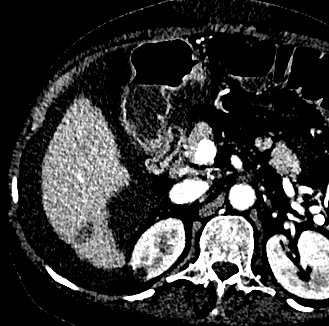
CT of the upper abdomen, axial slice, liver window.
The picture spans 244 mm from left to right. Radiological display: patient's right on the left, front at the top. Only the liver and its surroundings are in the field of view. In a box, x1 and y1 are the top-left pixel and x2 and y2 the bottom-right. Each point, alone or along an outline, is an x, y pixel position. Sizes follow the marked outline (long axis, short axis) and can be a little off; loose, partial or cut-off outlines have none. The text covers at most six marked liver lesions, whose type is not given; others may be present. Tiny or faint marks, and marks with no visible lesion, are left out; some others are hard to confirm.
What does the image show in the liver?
A hypoattenuating lesion is seen in the right hepatic lobe, toward the back. This slice passes near its lower end.
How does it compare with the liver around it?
It measures about 70 HU against about 115 HU in the liver around it.
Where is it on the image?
Location on the image: (86, 231).